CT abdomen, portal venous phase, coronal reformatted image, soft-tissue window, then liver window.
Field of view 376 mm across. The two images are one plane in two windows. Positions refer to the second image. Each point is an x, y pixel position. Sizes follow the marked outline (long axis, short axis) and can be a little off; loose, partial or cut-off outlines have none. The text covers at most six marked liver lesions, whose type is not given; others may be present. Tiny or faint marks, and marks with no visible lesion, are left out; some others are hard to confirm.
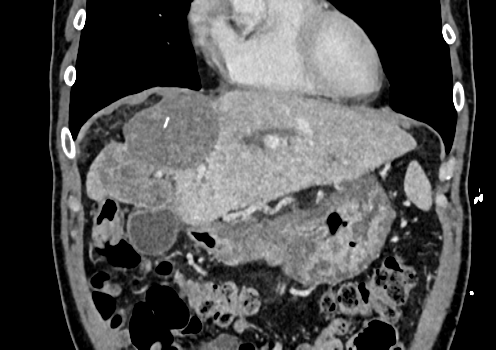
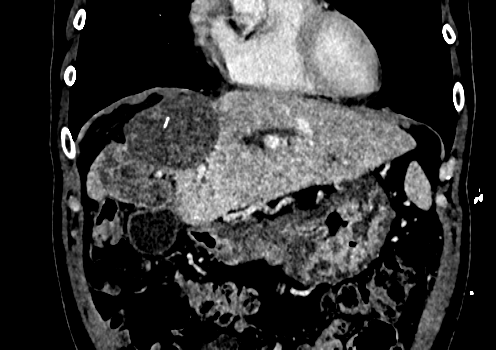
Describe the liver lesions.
There is a large poorly enhancing, hypoattenuating mass mostly in the right hepatic lobe.
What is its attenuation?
It is hypoattenuating to the liver parenchyma by about 50 HU (50 versus 100 HU). Its outline is notched, as when neighboring lesions touch.
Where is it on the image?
Position: (172, 137).